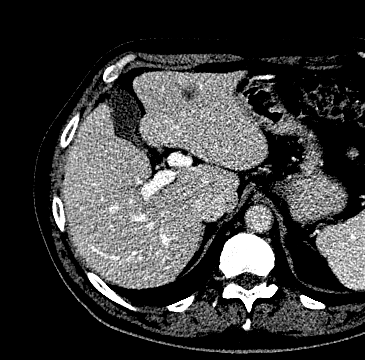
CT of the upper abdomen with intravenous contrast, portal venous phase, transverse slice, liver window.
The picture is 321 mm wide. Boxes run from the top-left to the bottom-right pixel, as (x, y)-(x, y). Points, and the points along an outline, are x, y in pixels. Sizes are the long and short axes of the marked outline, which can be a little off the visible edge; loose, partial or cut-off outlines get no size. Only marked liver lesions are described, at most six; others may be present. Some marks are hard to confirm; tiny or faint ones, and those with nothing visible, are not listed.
On this image: Poorly enhancing, hypoattenuating lesion in the left hepatic lobe, about 1.4 x 1.3 cm. It is hypoattenuating to the liver parenchyma by about 45 HU (50 versus 95 HU). Location on the image: (182, 86)-(196, 100).
Impression: Poorly enhancing, hypoattenuating lesion, 1.4 cm, in the left hepatic lobe.